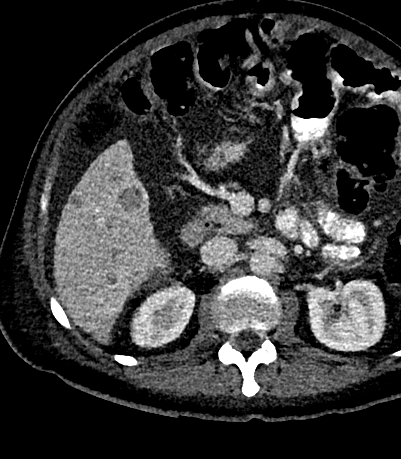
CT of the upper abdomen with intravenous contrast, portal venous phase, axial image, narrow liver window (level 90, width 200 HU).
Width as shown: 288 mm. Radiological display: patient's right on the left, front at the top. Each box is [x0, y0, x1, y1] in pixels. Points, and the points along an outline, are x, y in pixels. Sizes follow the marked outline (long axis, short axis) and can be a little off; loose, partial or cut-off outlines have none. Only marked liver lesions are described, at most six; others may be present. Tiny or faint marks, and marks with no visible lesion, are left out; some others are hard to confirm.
- Findings: This slice shows at least two marked liver lesions. (1) Round hypoattenuating focal lesion, 1.8 x 1.6 cm, in the right lobe, within [119, 187, 143, 210]. (2) 0.8 x 0.6 cm hypoattenuating focal lesion in the right hepatic lobe, within [71, 197, 81, 206]. Lesion 2 is too small to characterize.
- Appearance: Lesion 1's attenuation is about 80 HU; the adjacent liver is about 110 HU.
- Impression: Multiple liver lesions in the right lobe, up to 1.8 cm here.